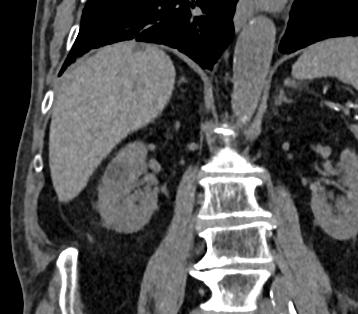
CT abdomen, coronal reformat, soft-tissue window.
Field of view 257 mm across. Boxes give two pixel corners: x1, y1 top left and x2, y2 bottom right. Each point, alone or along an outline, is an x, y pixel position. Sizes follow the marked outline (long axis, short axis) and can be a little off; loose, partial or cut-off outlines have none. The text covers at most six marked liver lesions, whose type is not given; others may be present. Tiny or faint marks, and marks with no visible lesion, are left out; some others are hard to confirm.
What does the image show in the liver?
This plane shows a hypoattenuating focal lesion in the right lobe, subcapsular, about 11 by 8 mm.
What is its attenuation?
It is hypoattenuating to the liver parenchyma by about 45 HU (15 versus 60 HU).
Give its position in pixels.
It lies within x1=132 y1=43 x2=146 y2=52.